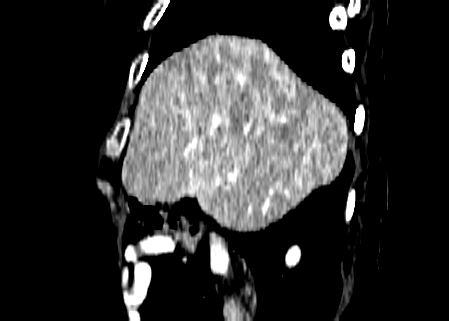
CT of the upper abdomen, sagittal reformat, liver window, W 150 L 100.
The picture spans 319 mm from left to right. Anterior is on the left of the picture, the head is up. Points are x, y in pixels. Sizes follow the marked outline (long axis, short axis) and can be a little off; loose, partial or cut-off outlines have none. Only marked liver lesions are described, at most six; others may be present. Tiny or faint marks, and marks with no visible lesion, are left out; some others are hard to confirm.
Findings: At least two marked liver lesions are seen on this plane. (1) Hypoattenuating focal lesion in the right hepatic lobe, at (285, 134). (2) Hypoattenuating focal lesion in the right liver lobe, at (255, 65). Lesion 1 is hypoattenuating to the liver parenchyma by about 20 HU (105 versus 125 HU).
Conclusion: Multiple liver lesions in the right lobe.